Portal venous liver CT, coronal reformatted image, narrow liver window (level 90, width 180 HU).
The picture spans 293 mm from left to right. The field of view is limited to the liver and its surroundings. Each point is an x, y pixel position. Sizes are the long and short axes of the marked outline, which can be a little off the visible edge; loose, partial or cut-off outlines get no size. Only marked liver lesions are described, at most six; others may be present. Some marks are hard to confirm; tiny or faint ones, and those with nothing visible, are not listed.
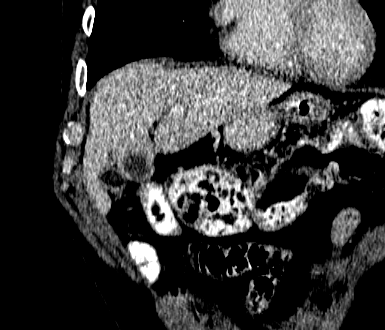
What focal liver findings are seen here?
A round hypoattenuating focal lesion is seen mainly in the right lobe; it measures about 2.2 x 1.9 cm on this plane.
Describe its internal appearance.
It measures about 30 HU against about 100 HU in the liver around it.